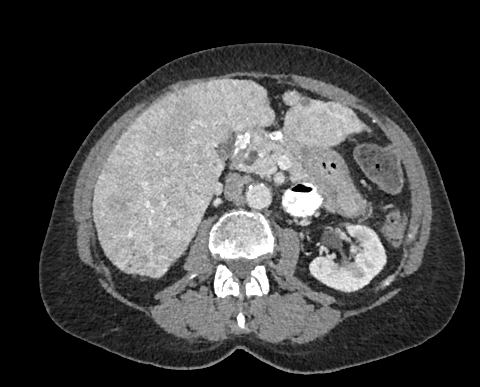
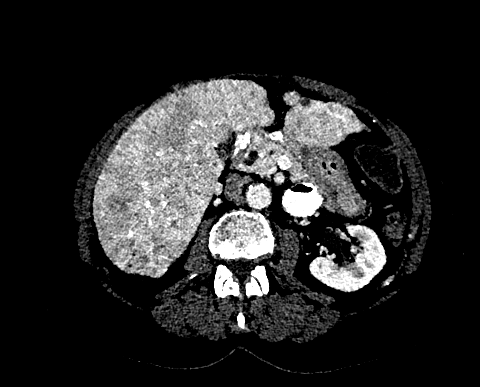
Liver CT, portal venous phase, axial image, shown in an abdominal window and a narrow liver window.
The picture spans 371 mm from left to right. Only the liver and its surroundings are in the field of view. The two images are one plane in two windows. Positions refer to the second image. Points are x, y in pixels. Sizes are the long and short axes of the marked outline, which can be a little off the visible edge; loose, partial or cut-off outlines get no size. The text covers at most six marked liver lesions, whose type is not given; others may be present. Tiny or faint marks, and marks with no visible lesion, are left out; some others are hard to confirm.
There are at least five marked areas on this slice; they are parts of at least four liver lesions. (1) Slightly hypoattenuating mass in the liver, at (173, 136). (2a) Part with heterogeneous contrast enhancement, in the right liver lobe, posteriorly, at (130, 255). (3) Rounded hypoattenuating focal lesion, 16 by 14 mm, in the right hepatic lobe, at (117, 203). (4) 5 mm hypoattenuating focal lesion in the left liver lobe, at (305, 103). (2b) Hypoattenuating part, 5 mm, in the right hepatic lobe, toward the back, at (154, 269). Lesion 4 is too small to characterize. Lesion 1 measures about 110 HU against about 125 HU in the liver around it.